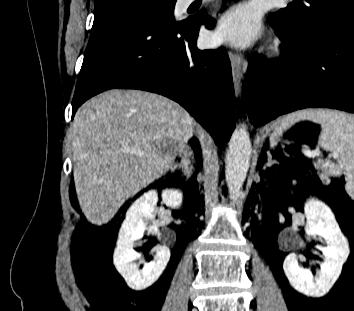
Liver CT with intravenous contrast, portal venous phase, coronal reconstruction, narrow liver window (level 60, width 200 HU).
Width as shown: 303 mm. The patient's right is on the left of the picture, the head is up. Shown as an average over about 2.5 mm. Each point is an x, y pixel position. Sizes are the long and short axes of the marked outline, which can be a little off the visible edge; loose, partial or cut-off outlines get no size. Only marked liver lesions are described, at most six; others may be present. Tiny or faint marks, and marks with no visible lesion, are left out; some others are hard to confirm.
{"findings": "There is an oval hypoattenuating lesion in the right lobe, measuring about 24 x 18 mm.", "appearance": "Its attenuation is about 55 HU; the adjacent liver is about 80 HU.", "impression": "Oval hypoattenuating lesion in the right lobe, 2.4 cm on this plane."}